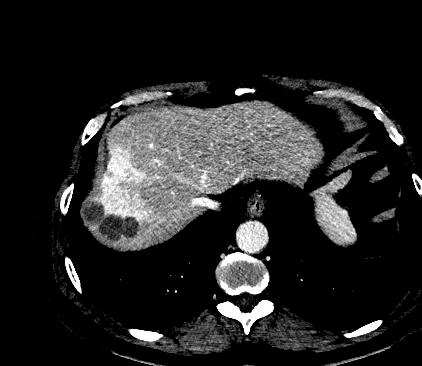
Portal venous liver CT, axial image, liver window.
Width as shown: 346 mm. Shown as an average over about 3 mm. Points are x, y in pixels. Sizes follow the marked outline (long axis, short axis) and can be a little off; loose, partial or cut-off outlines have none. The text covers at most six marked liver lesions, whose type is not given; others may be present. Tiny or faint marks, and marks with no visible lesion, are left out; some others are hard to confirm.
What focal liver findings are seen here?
Lobulated hypoattenuating, poorly enhancing lesion in the liver, subcapsular, about 50 x 21 mm overall.
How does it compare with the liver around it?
It measures about 55 HU against about 105 HU in the liver around it. It may consist of adjoining lesions.